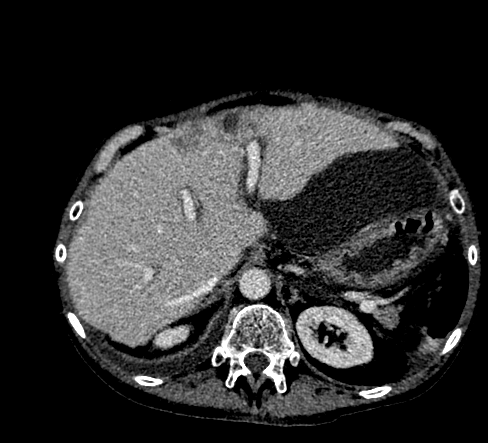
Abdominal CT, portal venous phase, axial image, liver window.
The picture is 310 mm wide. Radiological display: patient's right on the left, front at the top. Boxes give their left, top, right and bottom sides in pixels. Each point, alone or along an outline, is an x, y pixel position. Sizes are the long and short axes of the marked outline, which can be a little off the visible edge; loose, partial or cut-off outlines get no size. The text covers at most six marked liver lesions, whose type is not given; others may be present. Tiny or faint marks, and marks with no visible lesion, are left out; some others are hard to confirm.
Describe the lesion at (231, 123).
Lobulated hypoattenuating, poorly enhancing focal lesion in the left lobe. It is larger on the slices below. It is hypoattenuating to the liver parenchyma by about 50 HU (40 versus 90 HU). It could be a cluster of lesions or two adjacent lesions that have merged.
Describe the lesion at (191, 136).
Hypoattenuating lesion mainly in the left lobe. This slice passes near its upper end. Its attenuation is about 80 HU; the adjacent liver is about 105 HU.